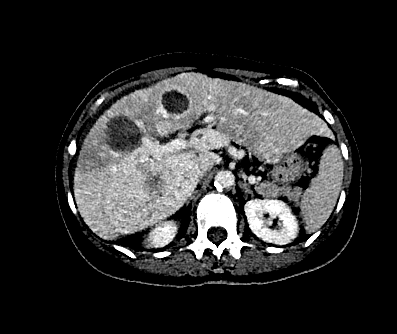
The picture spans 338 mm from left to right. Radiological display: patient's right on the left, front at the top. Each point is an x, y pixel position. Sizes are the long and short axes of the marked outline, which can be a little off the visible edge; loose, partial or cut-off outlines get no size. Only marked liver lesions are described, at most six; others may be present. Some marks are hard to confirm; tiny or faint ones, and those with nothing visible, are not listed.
Portal venous abdominal CT, axial slice, narrow liver window (level 90, width 160 HU).
FINDINGS: Three marked liver lesions are seen on this slice. (1) 34 x 31 mm round poorly enhancing, hypoattenuating lesion in the right liver lobe, at (122, 134). (2) 24 x 19 mm hypoattenuating focal lesion in the liver, at (174, 102). (3) 17 x 15 mm hypoattenuating lesion in the right hepatic lobe, at (154, 183). Lesion 1's attenuation is about 45 HU; the adjacent liver is about 105 HU. Its margin is well defined.
Summary: Three liver lesions, the largest 3.4 cm on this slice. All are hypoattenuating to the liver.